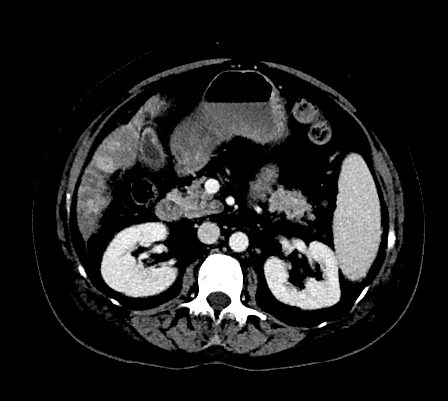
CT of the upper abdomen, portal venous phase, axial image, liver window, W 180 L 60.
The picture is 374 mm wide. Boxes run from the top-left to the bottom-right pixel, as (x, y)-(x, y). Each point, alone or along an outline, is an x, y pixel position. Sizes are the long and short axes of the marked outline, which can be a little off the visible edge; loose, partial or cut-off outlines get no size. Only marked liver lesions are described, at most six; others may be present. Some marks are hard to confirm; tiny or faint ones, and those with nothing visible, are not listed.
On this image: Faintly hypoattenuating focal lesion in the right liver lobe. This slice passes near its lower end. It is hypoattenuating to the liver parenchyma by about 10 HU (50 versus 60 HU). Position: (95, 190).
Conclusion: Faintly hypoattenuating focal lesion in the right liver lobe.